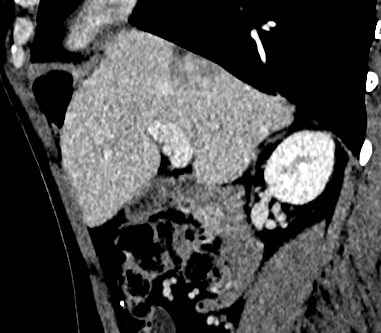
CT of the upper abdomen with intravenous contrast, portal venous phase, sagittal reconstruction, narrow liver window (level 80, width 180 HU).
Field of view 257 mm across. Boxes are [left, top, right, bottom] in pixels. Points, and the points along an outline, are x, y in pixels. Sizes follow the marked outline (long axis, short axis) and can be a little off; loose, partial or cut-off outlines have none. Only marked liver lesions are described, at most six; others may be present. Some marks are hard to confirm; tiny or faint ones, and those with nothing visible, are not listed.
FINDINGS: Hypoattenuating mass lesion in the liver. It measures about 85 HU against about 105 HU in the liver around it. Its outline is notched, as when neighboring lesions touch. It lies at (181, 74).
Summary: Hypoattenuating mass lesion in the liver on this plane.